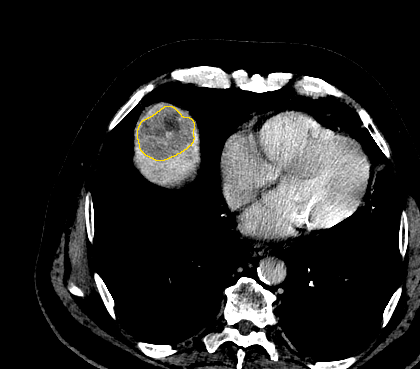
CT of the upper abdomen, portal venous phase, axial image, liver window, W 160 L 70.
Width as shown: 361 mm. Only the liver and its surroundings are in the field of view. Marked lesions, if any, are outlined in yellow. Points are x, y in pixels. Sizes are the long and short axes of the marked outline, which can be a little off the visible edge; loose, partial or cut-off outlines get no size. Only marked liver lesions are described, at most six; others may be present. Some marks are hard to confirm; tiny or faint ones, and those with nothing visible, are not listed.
Description: Hypoattenuating lesion in the liver, about 50 x 39 mm. It measures about 65 HU against about 95 HU in the liver around it. It enhances only in part, measuring from about 30 to 80 HU.
Impression: Hypoattenuating lesion in the liver, up to 5.0 cm here.